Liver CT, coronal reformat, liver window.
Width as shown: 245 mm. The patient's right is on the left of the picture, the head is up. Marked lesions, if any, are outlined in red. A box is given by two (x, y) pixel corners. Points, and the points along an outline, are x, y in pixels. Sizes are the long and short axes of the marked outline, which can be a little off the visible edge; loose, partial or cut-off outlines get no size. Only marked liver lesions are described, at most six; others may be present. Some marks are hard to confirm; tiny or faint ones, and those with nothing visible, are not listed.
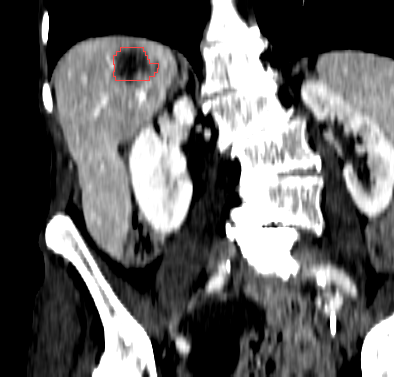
Findings: This plane shows a hypoattenuating focal lesion in the right liver lobe, about 28 by 21 mm. It measures about 55 HU against about 135 HU in the liver around it. It is heterogeneous, ranging from about 30 to 100 HU.
IMPRESSION: Hypoattenuating focal lesion in the right liver lobe, up to 2.8 cm here.